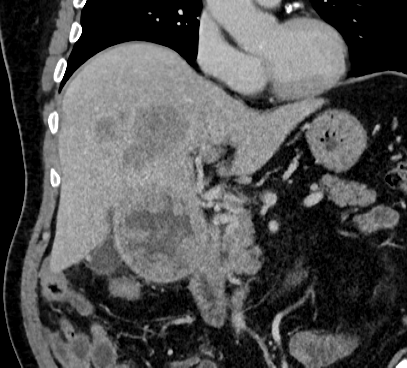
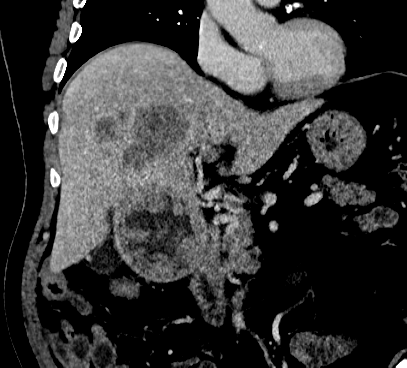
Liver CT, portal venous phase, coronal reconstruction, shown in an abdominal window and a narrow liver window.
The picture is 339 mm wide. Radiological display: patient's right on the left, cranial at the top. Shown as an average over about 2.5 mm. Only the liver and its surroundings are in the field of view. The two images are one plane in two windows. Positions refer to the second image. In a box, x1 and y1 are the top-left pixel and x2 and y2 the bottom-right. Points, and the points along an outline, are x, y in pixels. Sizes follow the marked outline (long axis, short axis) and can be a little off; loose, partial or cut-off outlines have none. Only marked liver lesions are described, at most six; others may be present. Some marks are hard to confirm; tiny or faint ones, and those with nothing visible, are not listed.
FINDINGS: This plane shows three marked areas that join into one lesion outside it. (1a) Large hypoattenuating part, in the right lobe, subcapsular, at (158, 231). (1b) 64 x 44 mm hypoattenuating part in the right liver lobe, within x1=123 y1=106 x2=187 y2=170. (1c) Hypoattenuating part in the right hepatic lobe, 31 x 22 mm overall, within x1=96 y1=112 x2=126 y2=141. Part 1a measures about 55 HU against about 95 HU in the liver around it. It is partially enhancing, ranging from about 10 to 85 HU.